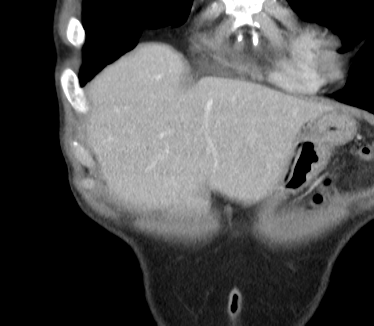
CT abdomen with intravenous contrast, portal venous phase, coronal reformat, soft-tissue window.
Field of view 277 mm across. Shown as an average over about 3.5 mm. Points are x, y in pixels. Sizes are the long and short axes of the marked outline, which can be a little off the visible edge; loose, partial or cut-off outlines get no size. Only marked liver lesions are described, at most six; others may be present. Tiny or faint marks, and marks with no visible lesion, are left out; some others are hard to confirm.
This plane shows a hypoattenuating lesion in the left liver lobe. Its attenuation is about 85 HU; the adjacent liver is about 120 HU. It lies at (204, 188).